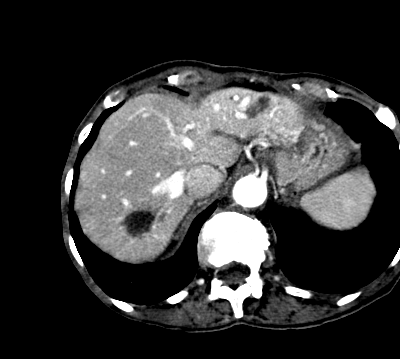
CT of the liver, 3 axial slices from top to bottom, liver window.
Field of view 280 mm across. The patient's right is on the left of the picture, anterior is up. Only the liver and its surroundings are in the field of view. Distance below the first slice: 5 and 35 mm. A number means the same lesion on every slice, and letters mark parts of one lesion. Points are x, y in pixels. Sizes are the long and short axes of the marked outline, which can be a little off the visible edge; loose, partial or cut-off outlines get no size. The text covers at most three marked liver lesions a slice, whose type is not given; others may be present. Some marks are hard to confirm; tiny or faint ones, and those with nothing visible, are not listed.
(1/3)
Two marked liver lesions are seen on this slice. (1) Hypoattenuating lesion in the right hepatic lobe, toward the back, at (139, 222). (2) 20 by 10 mm hypoattenuating lesion in the left liver lobe, at (261, 104). Lesion 1's attenuation is about 30 HU; the adjacent liver is about 120 HU.
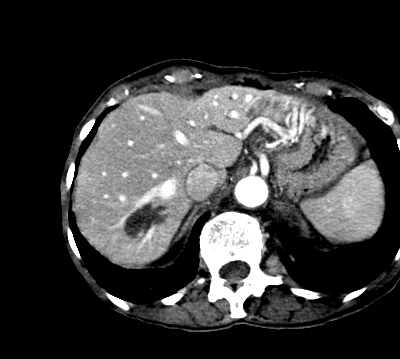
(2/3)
This slice shows at least two marked liver lesions. (1) 31 by 18 mm hypoattenuating lesion in the right liver lobe, at (139, 222). (2) Hypoattenuating lesion, in the left hepatic lobe, at (253, 111). It is larger on the slices above. Lesion 1 measures about 50 HU against about 125 HU in the liver around it.
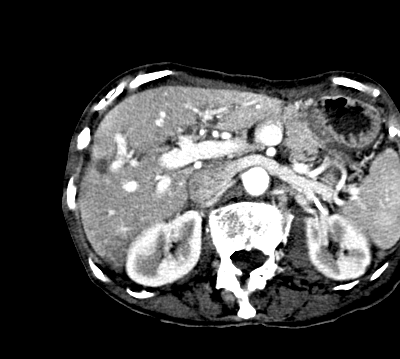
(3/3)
(3) A round hypoattenuating lesion is seen in the right liver lobe; it measures about 11 by 11 mm on this slice. It is hypoattenuating to the liver parenchyma by about 50 HU (70 versus 120 HU). Position: (103, 166).
Summary: The scan holds three marked liver lesions in both lobes.